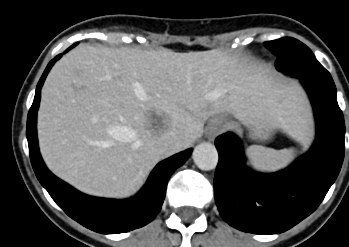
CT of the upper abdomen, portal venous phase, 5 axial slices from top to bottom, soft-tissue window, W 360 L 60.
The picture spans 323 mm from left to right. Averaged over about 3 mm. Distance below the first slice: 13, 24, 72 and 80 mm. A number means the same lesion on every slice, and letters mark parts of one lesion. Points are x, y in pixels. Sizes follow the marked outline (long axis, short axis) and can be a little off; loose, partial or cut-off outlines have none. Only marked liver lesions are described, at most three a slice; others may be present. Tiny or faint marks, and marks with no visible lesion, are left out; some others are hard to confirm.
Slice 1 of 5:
This slice shows at least three marked liver lesions. (1) 28 by 26 mm hypoattenuating focal lesion in the liver, at (156, 122). (2) 9 mm hypoattenuating focal lesion in the liver, at (208, 107). (3) Hypoattenuating lesion, in the right liver lobe, at (82, 87). Lesion 1 measures about 70 HU against about 110 HU in the liver around it.
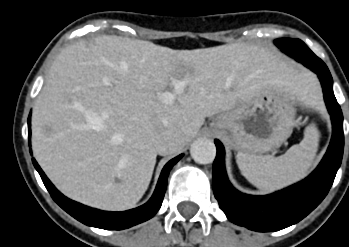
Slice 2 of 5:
At least six marked liver lesions are seen on this slice. (4) Hypoattenuating focal lesion, 19 by 16 mm, in the left liver lobe, at (182, 68). (5) 11 by 10 mm rounded hypoattenuating lesion in the right lobe, at (47, 130). (1) Mildly hypoattenuating lesion in the liver, at (158, 127). It is larger on the slices above. Lesion 4 is hypoattenuating to the liver parenchyma by about 30 HU (85 versus 115 HU).
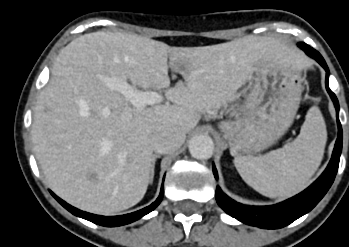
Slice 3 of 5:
This slice shows three marked liver lesions. (4) Oval hypoattenuating focal lesion, 22 by 16 mm, in the left liver lobe, at (182, 65). (6) 12 by 10 mm hypoattenuating lesion in the right hepatic lobe, toward the back, at (91, 176). (7) Hypoattenuating focal lesion, 6 mm, in the right liver lobe, at (46, 109). At this size, lesion 7 is too small to characterize. Lesion 4 is hypoattenuating to the liver parenchyma by about 30 HU (75 versus 105 HU).
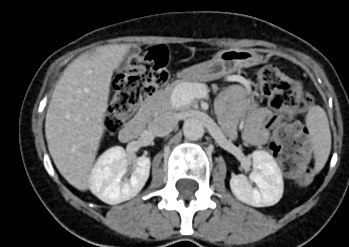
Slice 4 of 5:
(8) A hypoattenuating lesion is seen in the right liver lobe, toward the front. This slice passes near its lower end. Position: (91, 51).
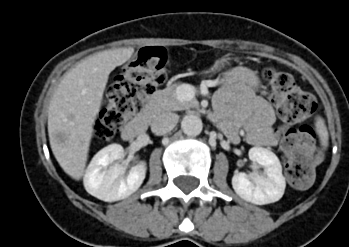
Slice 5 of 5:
Two marked liver lesions are seen on this slice. (9) Rounded hypoattenuating focal lesion, 14 by 13 mm, in the right hepatic lobe, at (61, 137). (10) 6 mm hypoattenuating lesion in the right hepatic lobe, at (71, 116). Lesion 10 is too small to characterize. Lesion 9 measures about 75 HU against about 110 HU in the liver around it.
IMPRESSION: More than 15 liver lesions are marked in the scan in both lobes.